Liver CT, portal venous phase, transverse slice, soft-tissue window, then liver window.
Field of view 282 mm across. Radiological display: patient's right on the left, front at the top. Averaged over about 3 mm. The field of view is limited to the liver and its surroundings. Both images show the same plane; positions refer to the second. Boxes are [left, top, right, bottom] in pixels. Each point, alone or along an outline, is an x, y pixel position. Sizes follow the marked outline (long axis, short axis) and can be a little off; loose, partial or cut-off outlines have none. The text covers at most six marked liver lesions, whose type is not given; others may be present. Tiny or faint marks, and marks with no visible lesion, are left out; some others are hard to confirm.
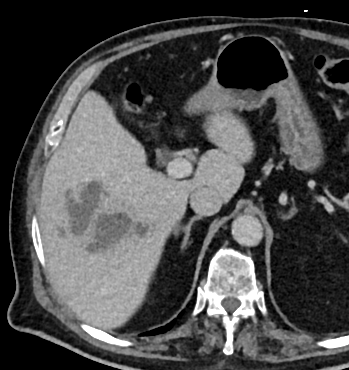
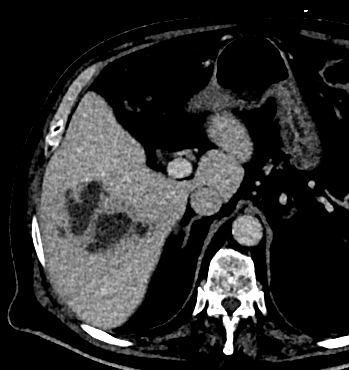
- Findings: A hypoattenuating lesion is seen in the right hepatic lobe; it measures about 76 by 59 mm overall on this slice.
- Appearance: It is hypoattenuating to the liver parenchyma by about 55 HU (40 versus 95 HU). It is partially enhancing, ranging from about 20 to 85 HU. It may consist of adjoining lesions.
- Position: 92,181 101,183 108,194 103,202 104,209 107,211 125,210 136,220 148,224 150,230 145,236 132,237 112,251 105,253 89,253 70,238 59,236 57,226 65,217 63,211 64,193 67,190 76,193 84,184.
- Impression: Hypoattenuating lesion in the right hepatic lobe, 7.6 cm on this slice.